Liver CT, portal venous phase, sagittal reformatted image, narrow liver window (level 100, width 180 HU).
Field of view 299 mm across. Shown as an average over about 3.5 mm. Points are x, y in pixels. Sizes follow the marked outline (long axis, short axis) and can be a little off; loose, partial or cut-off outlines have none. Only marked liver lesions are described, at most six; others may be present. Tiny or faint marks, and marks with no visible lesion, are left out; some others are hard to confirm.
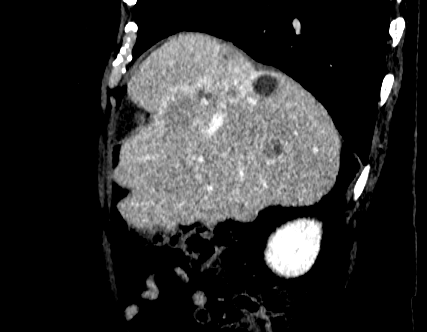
- Findings: This plane shows three marked liver lesions. (1) Hypoattenuating focal lesion in the right liver lobe, at (180, 112). (2) 18 by 16 mm round hypoattenuating, poorly enhancing focal lesion in the right hepatic lobe, at (264, 85). (3) Round hypoattenuating focal lesion, 11 by 11 mm, in the right liver lobe, posteriorly, at (273, 148).
- Appearance: Lesion 1 is hypoattenuating to the liver parenchyma by about 20 HU (105 versus 125 HU).
- Impression: Three liver lesions in the right lobe on this plane. All are hypoattenuating to the liver.